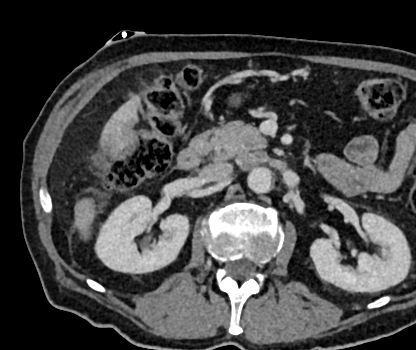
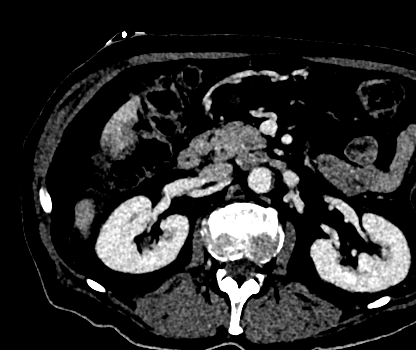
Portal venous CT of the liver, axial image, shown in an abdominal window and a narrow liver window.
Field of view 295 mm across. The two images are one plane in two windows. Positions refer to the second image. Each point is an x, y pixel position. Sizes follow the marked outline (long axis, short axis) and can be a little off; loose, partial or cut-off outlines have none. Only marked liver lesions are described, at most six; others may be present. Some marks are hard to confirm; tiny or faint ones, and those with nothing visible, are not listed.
{"findings": "One marked liver lesion appears as two separate parts on this slice. (1a) Part, in the right liver lobe, subcapsular, at (111, 142). This slice passes near its lower end. (1b) Part, in the right lobe, at (84, 211). It is larger on the slices above.", "appearance": "Part 1a enhances unevenly, from about 55 to 105 HU."}